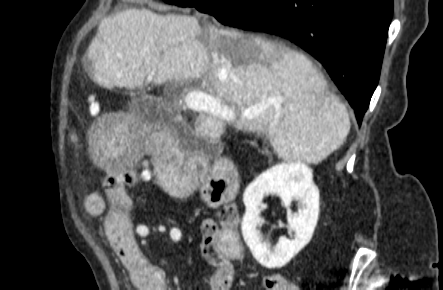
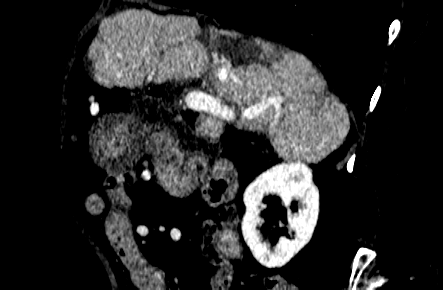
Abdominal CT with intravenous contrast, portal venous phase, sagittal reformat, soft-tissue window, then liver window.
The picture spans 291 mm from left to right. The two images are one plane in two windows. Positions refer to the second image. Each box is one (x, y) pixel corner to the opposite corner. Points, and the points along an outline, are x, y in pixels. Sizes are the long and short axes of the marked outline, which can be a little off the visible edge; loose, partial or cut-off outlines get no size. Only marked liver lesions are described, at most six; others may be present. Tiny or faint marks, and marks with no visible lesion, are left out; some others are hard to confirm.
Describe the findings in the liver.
There is a hypoattenuating, poorly enhancing lesion in the right lobe.
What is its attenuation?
Its attenuation is about 55 HU; the adjacent liver is about 120 HU.
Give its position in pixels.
Position: (241, 49).